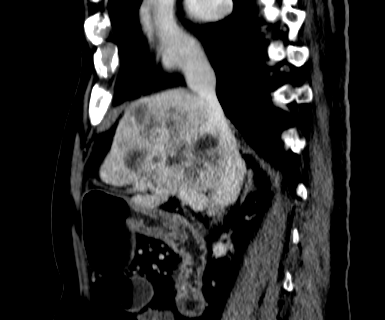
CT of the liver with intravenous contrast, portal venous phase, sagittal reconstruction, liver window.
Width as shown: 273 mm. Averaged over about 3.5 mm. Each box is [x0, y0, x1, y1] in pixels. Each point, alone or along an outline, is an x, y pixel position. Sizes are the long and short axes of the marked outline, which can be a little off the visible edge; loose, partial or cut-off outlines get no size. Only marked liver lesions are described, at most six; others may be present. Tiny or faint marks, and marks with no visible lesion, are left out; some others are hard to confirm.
There is a large lobulated hypoattenuating mass in the liver. It measures about 90 HU against about 110 HU in the liver around it. It shows heterogeneous contrast enhancement, from about 45 to 120 HU. It may consist of adjoining lesions. Location on the image: (171, 156).